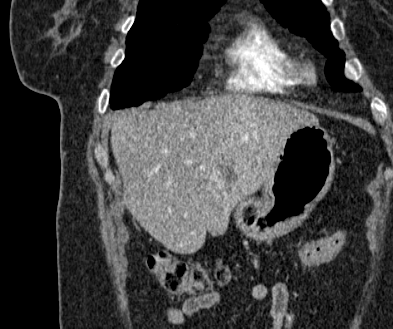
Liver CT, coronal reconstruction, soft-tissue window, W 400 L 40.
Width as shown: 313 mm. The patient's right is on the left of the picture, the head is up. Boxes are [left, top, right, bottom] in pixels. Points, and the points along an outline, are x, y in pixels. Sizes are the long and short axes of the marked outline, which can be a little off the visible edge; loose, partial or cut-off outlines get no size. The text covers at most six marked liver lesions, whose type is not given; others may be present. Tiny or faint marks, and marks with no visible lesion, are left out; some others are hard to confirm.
There is a heterogeneous lesion in the left lobe. Its attenuation is heterogeneous, from about 0 to 120 HU. Location on the image: (225, 176).